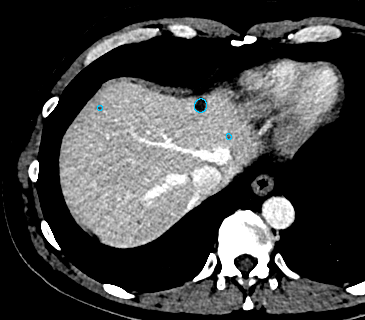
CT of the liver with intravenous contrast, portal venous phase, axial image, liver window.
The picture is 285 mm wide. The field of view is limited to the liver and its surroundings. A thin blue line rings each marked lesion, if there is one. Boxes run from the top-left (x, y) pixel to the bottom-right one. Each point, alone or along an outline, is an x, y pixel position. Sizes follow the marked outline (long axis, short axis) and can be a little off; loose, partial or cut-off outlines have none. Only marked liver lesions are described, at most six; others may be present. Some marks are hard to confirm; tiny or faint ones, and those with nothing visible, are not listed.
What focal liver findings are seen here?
This slice shows three marked liver lesions. (1) 1.0 x 0.9 cm rounded hypoattenuating lesion in the liver, at (200, 105). (2) Hypoattenuating focal lesion, 0.4 cm, in the liver, at (228, 136). (3) Hypoattenuating lesion, 0.3 cm, in the right hepatic lobe, anteriorly, at (99, 107). At this size, lesions 2 and 3 are too small to characterize.
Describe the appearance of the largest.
Lesion 1 measures about 10 HU against about 105 HU in the liver around it. Its margin is well defined.